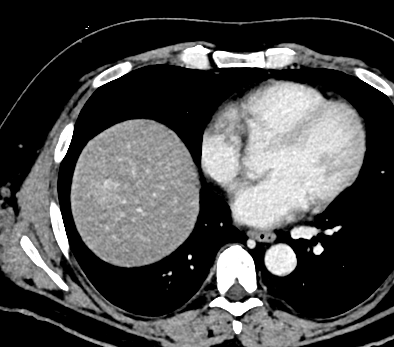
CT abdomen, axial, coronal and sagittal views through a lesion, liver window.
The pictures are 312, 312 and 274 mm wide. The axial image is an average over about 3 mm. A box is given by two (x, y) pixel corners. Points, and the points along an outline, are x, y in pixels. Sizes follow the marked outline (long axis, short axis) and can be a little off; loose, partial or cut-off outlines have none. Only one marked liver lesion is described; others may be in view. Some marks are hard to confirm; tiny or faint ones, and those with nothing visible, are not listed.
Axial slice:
A slightly hyperattenuating lesion is seen in the right liver lobe. It is hyperattenuating to the liver parenchyma by about 15 HU (85 versus 70 HU). It lies at (107, 194).
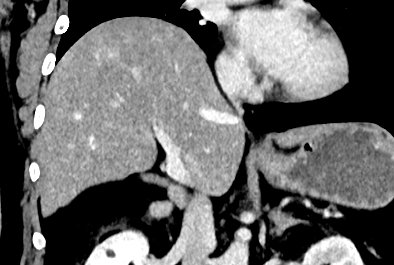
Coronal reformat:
21 x 18 mm. It lies within (94, 44)-(119, 62).
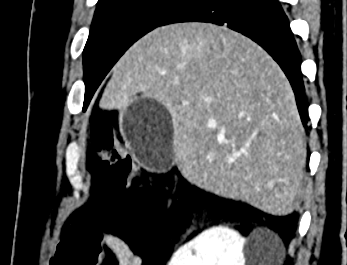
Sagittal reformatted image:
Location on the image: (189, 52).
Impression: Slightly hyperattenuating lesion in the right liver lobe.